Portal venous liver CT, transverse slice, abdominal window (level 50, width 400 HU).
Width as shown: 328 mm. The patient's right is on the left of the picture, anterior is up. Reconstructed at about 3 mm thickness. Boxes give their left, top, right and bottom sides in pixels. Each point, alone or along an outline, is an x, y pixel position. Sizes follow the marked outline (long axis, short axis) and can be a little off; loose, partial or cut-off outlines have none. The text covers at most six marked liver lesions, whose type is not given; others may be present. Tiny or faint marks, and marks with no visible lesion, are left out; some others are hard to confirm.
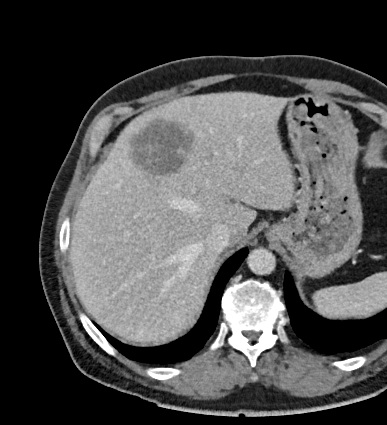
- Findings: A round hypoattenuating, poorly enhancing mass is seen in the liver; it measures about 57 x 49 mm on this slice.
- Appearance: It measures about 45 HU against about 110 HU in the liver around it.
- Position: (154, 119) (163, 119) (166, 121) (171, 121) (181, 124) (191, 131) (193, 134) (194, 138) (191, 151) (188, 154) (185, 162) (175, 172) (171, 172) (164, 175) (151, 174) (137, 166) (131, 158) (130, 154) (131, 136) (144, 127) (147, 123).
- Impression: Round hypoattenuating, poorly enhancing mass in the liver, up to 5.7 cm here.